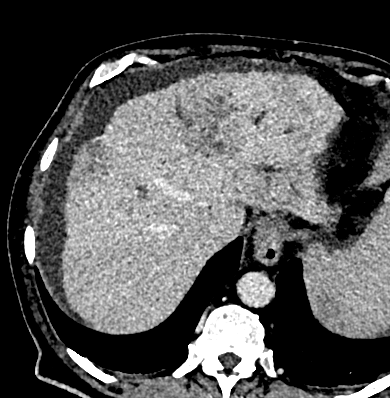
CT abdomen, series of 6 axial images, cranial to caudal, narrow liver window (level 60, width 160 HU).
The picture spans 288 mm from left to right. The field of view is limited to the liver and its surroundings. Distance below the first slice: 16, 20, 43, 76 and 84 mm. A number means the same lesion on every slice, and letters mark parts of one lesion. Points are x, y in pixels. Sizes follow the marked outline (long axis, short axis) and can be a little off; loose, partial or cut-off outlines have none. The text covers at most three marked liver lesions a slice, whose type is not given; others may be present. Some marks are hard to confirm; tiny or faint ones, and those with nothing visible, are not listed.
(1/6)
This slice shows two marked liver lesions. (1) Hypoattenuating mass, in the left hepatic lobe, at (204, 120). (2) Hypoattenuating lesion mostly in the right hepatic lobe, at (94, 166). Lesion 1 measures about 65 HU against about 85 HU in the liver around it.
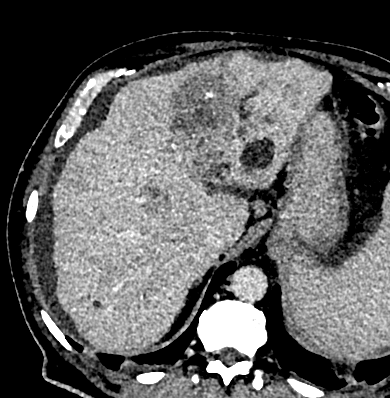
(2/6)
Three marked liver lesions are seen on this slice. (1) Large hypoattenuating mass lesion in the left liver lobe, at (205, 110). (3) Hypoattenuating lesion, 2.7 x 2.2 cm, in the left lobe, at (258, 154). (4) 0.6 cm hypoattenuating lesion in the right liver lobe, posteriorly, at (97, 304). Lesion 4 is too small to characterize. Lesion 1 measures about 60 HU against about 80 HU in the liver around it.
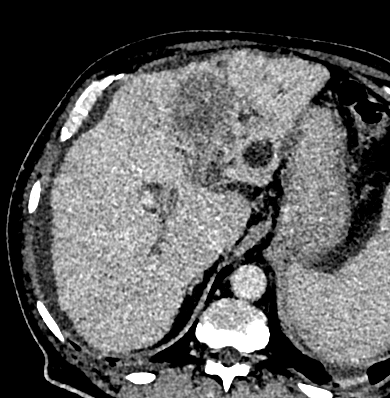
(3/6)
This slice shows at least two marked liver lesions. (1) Large hypoattenuating mass lesion in the left liver lobe, at (205, 109). (3) 2.4 x 2.1 cm hypoattenuating lesion in the left hepatic lobe, at (258, 154). Lesion 1's attenuation is about 55 HU; the adjacent liver is about 80 HU.
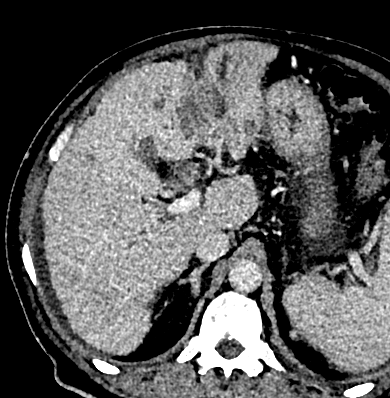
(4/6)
Four marked liver lesions are seen on this slice. (1) Large hypoattenuating lesion, in the left liver lobe, at (205, 109). (5) Hypoattenuating lesion, in the liver, at (148, 144). (6) 0.9 cm hypoattenuating lesion in the left lobe, at (159, 104). Lesion 1's attenuation is about 60 HU; the adjacent liver is about 80 HU. Its attenuation is heterogeneous, from about 25 to 85 HU.
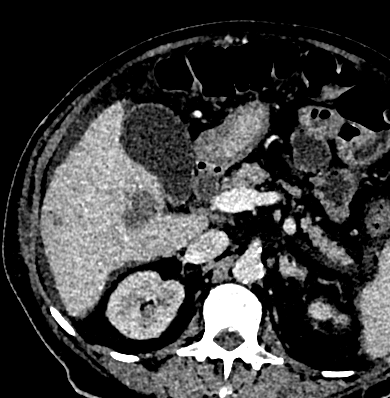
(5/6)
This slice shows two marked liver lesions. (7) 3.1 x 2.2 cm hypoattenuating mass mostly in the right hepatic lobe, at (142, 207). (8) Oval hypoattenuating lesion in the right liver lobe, at (55, 220). This slice passes near its upper end. Lesion 7 is hypoattenuating to the liver parenchyma by about 45 HU (40 versus 85 HU).
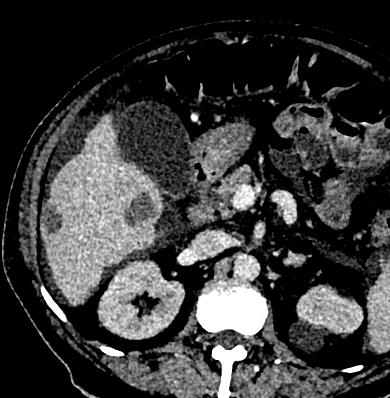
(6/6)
This slice shows two marked liver lesions. (7) 2.7 x 2.1 cm hypoattenuating lesion mostly in the right hepatic lobe, at (141, 209). (8) 2.0 x 1.6 cm hypoattenuating lesion in the right liver lobe, at (51, 219). Lesion 7's attenuation is about 40 HU; the adjacent liver is about 85 HU.
Summary: The scan holds more than 15 marked liver lesions in both lobes.